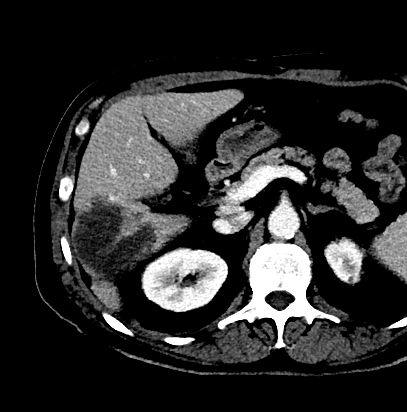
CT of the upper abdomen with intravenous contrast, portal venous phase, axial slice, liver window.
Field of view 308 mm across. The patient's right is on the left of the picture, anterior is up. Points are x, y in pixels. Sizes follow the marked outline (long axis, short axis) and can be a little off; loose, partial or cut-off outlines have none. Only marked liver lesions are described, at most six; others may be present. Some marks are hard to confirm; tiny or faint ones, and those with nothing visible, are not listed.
- Findings: This slice shows a hypoattenuating mass in the right lobe, subcapsular, about 65 x 64 mm.
- Appearance: It measures about 30 HU against about 85 HU in the liver around it. It is partially enhancing, ranging from about 15 to 70 HU.
- Impression: Hypoattenuating mass, 6.5 cm, in the right lobe.